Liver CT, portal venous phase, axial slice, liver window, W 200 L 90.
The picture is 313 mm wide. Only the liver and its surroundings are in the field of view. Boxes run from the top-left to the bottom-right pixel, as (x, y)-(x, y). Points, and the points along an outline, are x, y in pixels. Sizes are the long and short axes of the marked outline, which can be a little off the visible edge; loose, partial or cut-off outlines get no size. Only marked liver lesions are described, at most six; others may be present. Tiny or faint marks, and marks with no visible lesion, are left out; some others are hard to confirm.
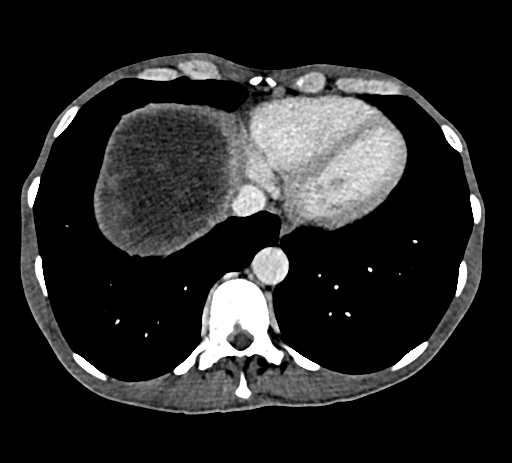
A large hypoattenuating mass lesion is seen in the liver. It is hypoattenuating to the liver parenchyma by about 100 HU (35 versus 135 HU). It enhances only in part, measuring from about 15 to 75 HU. Location on the image: (172, 164).